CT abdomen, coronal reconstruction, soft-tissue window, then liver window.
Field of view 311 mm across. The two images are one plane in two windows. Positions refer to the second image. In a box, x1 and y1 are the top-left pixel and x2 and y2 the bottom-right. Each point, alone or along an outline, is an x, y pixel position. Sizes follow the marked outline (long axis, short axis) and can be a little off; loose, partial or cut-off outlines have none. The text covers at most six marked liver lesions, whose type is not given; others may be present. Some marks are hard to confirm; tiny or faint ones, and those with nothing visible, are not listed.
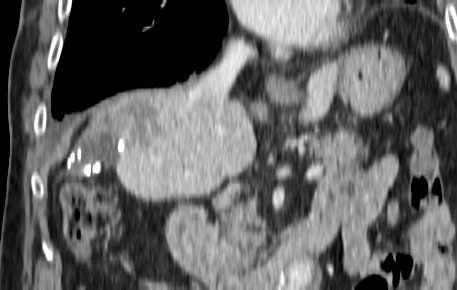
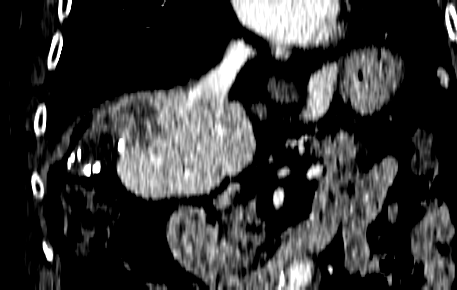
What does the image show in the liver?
A hypoattenuating lesion is seen in the right hepatic lobe; it measures about 45 x 37 mm on this plane.
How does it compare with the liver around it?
It is hypoattenuating to the liver parenchyma by about 50 HU (75 versus 125 HU). It is heterogeneous, ranging from about 45 to 110 HU.
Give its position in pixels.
Position: x1=98 y1=95 x2=162 y2=149.